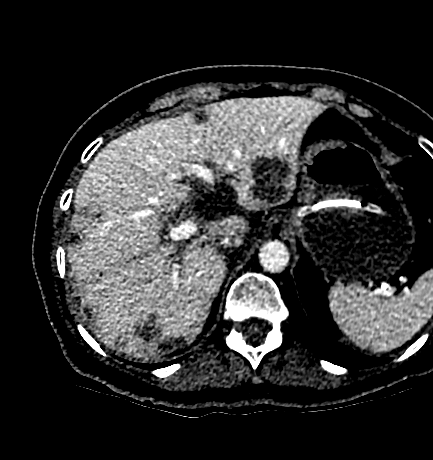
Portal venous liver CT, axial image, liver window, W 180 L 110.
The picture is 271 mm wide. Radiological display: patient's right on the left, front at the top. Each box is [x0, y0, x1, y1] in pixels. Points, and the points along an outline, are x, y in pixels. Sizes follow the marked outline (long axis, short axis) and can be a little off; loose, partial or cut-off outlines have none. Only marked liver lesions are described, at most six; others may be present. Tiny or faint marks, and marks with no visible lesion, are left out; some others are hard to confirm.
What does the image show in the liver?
Seven marked liver lesions are seen on this slice. (1) Hypoattenuating lesion in the liver, at (210, 203). (2) Round hypoattenuating, poorly enhancing mass, 3.1 x 3.0 cm, in the liver, within [251, 157, 292, 203]. (3) Hypoattenuating focal lesion, 1.8 x 1.7 cm, in the right lobe, toward the back, within [135, 314, 161, 341]. (4) Hypoattenuating lesion in the right liver lobe, toward the back, at (165, 348). (5) Hypoattenuating focal lesion in the left hepatic lobe, at (200, 116). It is larger on the slices below. (6) Hypoattenuating lesion, 0.6 cm, in the right hepatic lobe, within [71, 234, 80, 242].